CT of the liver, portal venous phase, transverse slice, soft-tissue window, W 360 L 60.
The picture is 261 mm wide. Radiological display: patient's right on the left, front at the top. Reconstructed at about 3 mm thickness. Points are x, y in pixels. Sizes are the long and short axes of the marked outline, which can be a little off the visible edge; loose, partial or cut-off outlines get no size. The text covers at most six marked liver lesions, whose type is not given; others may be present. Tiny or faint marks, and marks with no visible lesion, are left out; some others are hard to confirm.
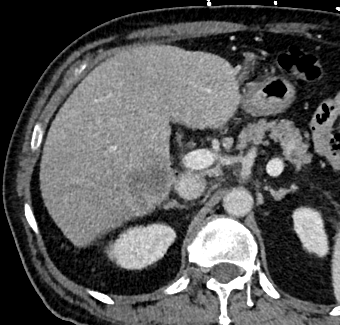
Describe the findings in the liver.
This slice shows a poorly enhancing, hypoattenuating lesion mainly in the right lobe. This slice passes near its lower end.
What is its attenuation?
Its attenuation is about 55 HU; the adjacent liver is about 85 HU.
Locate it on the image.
Position: (151, 180).